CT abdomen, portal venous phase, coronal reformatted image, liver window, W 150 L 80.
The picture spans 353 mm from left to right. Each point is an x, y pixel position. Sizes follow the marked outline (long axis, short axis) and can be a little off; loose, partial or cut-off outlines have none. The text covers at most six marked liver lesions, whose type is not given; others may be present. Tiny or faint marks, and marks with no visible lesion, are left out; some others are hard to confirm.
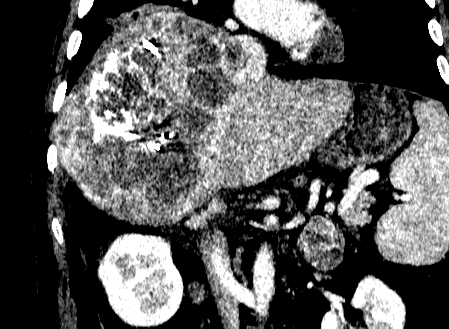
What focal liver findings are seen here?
Large heterogeneous mass mainly in the right lobe, subcapsular.
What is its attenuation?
It contains markedly hyperattenuating material (over 1000 HU).
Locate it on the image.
It lies at (136, 132).